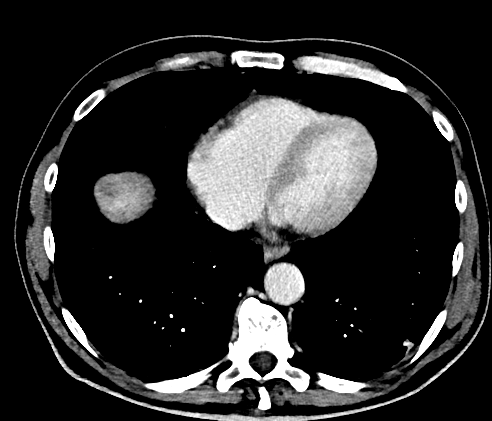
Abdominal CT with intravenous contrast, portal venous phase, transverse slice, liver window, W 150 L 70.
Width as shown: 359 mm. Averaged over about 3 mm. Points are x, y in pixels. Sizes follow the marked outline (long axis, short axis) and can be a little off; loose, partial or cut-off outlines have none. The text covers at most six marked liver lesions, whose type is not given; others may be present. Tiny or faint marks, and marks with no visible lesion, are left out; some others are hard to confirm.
Hypoattenuating lesion in the right lobe. This slice passes near its upper end. It lies at (109, 189).